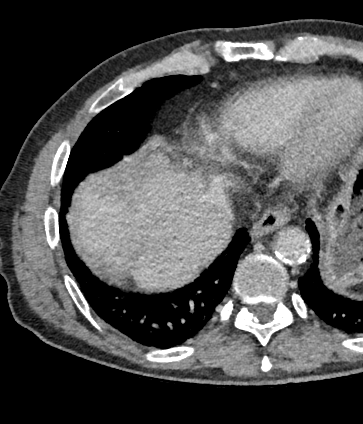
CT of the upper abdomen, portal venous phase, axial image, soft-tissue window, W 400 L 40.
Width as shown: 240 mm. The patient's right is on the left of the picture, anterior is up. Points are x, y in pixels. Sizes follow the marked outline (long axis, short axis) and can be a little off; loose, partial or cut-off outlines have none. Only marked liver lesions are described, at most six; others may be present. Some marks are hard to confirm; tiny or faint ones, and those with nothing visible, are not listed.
No liver lesion is outlined on this slice. The liver measures about 105 HU.